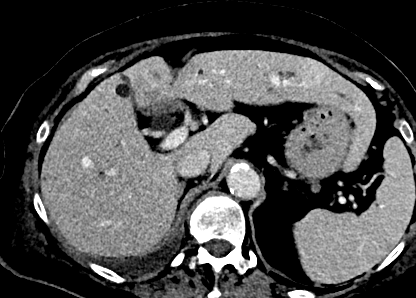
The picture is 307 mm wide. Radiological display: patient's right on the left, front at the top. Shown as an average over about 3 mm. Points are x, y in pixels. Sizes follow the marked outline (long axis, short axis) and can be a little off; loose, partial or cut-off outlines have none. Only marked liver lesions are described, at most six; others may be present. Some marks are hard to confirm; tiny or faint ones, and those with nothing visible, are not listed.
Portal venous abdominal CT, axial slice, liver window, W 180 L 70.
Hypoattenuating focal lesion in the liver. Its attenuation is about 0 HU; the adjacent liver is about 90 HU. It is well circumscribed. Position: (124, 90).